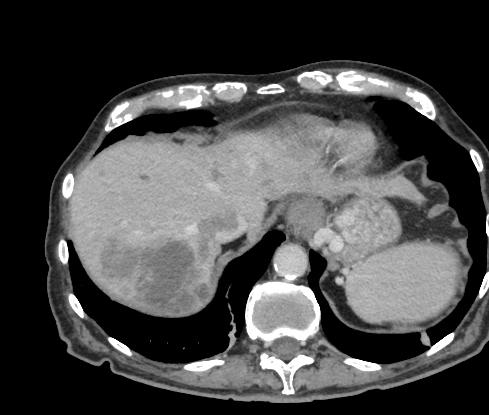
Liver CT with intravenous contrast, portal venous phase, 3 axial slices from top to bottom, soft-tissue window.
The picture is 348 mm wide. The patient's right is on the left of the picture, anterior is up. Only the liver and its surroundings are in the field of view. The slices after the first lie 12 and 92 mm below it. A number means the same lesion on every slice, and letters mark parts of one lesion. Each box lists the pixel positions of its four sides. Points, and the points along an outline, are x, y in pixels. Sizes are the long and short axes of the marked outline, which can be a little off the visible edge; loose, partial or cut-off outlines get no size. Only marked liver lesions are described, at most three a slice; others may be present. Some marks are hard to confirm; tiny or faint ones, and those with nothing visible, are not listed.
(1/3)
This slice shows three marked areas, which belong to two liver lesions. (1) 8.2 x 5.3 cm hypoattenuating mass lesion in the right lobe, within left=100, top=239, right=210, bottom=313. (2a) Hypoattenuating part, 2.6 x 1.3 cm, in the liver, within left=200, top=214, right=235, bottom=238. (2b) Hypoattenuating part, in the right liver lobe, at (203, 251). Lesion 1 is hypoattenuating to the liver parenchyma by about 60 HU (45 versus 105 HU). It is partially enhancing, ranging from about 20 to 80 HU.
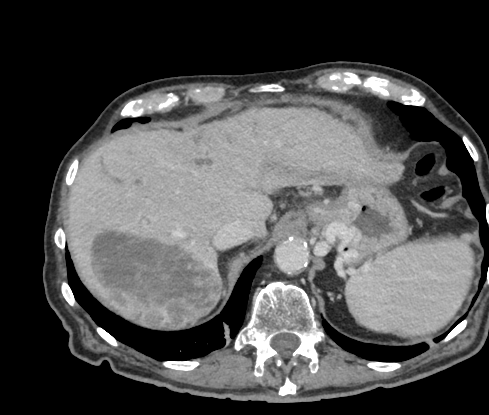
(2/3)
(1) An oval hypoattenuating mass lesion is seen in the right lobe; it measures about 9.7 x 6.0 cm on this slice. Its attenuation is about 45 HU; the adjacent liver is about 105 HU. It enhances only in part, measuring from about 25 to 85 HU. It lies within left=92, top=231, right=220, bottom=327.
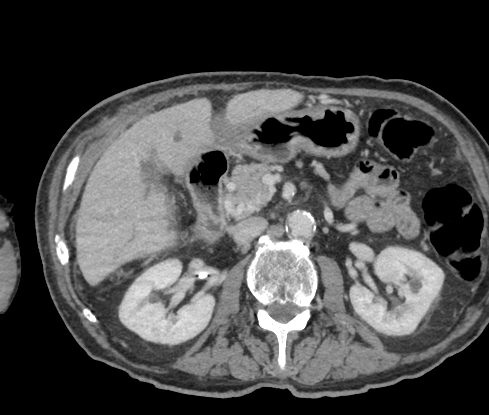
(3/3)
(3) This slice shows a hypoattenuating lesion in the liver. It lies at (177, 137).
IMPRESSION: These slices show three marked liver lesions. The largest is 9.2 x 6.9 x 7.1 cm in extent (transverse x anteroposterior x craniocaudal), about 160 mL.